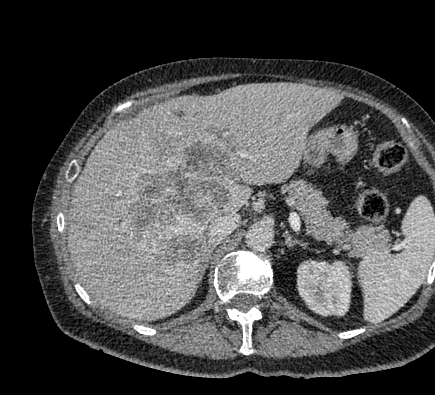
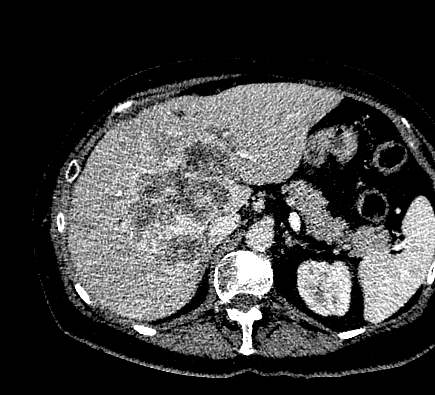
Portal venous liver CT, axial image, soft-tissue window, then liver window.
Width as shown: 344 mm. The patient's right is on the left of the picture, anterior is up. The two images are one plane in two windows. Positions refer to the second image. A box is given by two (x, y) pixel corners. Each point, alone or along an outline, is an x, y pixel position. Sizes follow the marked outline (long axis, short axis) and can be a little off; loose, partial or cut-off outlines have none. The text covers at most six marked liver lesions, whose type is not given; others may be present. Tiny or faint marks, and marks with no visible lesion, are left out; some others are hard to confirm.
Findings: Two marked liver lesions are seen on this slice. (1) Hypoattenuating lesion, 10.4 x 6.7 cm overall, in the liver, within (128, 142)-(231, 265). (2) 0.6 cm hypoattenuating lesion in the liver, within (176, 111)-(182, 116). Lesion 2 is too small to characterize. Lesion 1 measures about 65 HU against about 95 HU in the liver around it. It is partially enhancing, ranging from about 25 to 110 HU. It could be a cluster of lesions or two adjacent lesions that have merged.
Summary: Two liver lesions in both lobes, the largest 10.4 cm on this slice.